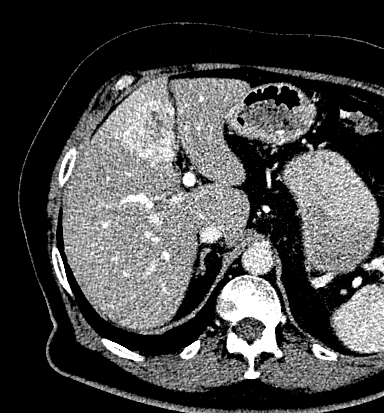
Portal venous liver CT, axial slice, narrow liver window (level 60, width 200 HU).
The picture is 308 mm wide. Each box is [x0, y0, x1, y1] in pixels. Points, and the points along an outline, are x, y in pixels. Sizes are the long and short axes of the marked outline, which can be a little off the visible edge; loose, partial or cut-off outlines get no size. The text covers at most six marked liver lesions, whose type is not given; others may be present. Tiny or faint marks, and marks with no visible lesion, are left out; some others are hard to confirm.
FINDINGS: This slice shows a lesion with heterogeneous contrast enhancement in the liver, about 46 x 40 mm. It ranges from about 65 to 145 HU. Location on the image: [124, 105, 173, 157].
Impression: Lesion with heterogeneous contrast enhancement in the liver, 4.6 cm on this slice.